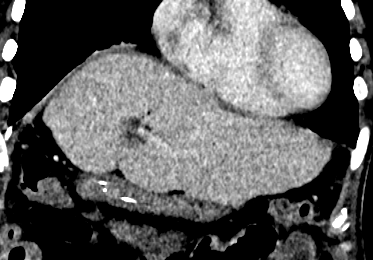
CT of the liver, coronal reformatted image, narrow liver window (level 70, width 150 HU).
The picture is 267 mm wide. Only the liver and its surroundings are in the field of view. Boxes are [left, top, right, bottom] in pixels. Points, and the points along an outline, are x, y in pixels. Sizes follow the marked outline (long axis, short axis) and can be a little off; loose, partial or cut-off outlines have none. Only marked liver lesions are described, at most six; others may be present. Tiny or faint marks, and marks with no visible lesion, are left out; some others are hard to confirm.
No focal liver lesion is marked on this plane.